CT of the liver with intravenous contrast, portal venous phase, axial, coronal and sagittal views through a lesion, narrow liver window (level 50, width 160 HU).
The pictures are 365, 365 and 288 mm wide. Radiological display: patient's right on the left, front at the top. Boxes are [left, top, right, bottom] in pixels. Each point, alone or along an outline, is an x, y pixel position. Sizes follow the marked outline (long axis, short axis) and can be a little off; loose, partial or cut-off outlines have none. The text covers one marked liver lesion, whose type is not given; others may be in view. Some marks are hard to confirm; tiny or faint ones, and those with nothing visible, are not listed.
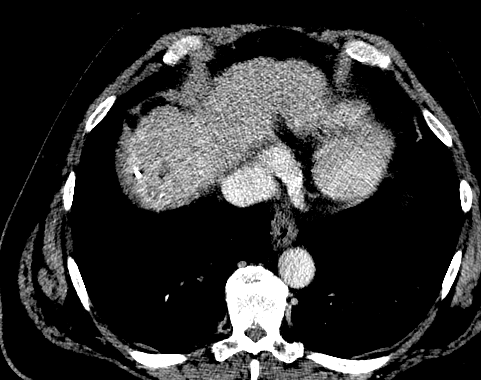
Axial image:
There is a hypoattenuating focal lesion in the liver, measuring about 12 x 8 mm. It measures about 40 HU against about 70 HU in the liver around it. Its bounding box is [159, 163, 169, 177].
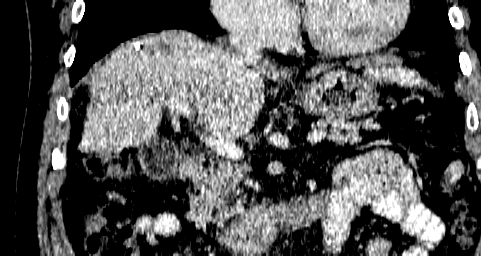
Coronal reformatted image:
10 x 7 mm. Position: [159, 42, 169, 52].
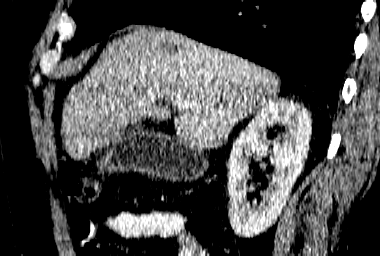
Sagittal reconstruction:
11 x 8 mm. Its bounding box is [163, 42, 177, 52].
Conclusion: The lesion spans 8 mm transverse, 11 mm anteroposterior and 8 mm craniocaudal, volume about 0.41 mL.